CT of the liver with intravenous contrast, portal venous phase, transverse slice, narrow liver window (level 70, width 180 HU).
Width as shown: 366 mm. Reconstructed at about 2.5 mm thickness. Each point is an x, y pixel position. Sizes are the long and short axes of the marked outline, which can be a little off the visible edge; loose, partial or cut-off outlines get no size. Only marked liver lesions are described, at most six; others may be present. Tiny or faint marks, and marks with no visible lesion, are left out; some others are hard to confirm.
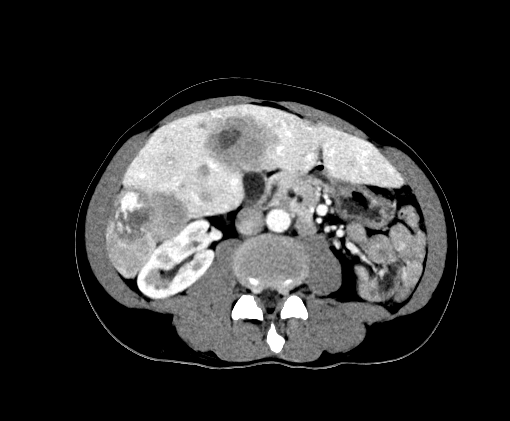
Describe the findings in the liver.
At least four marked liver lesions are seen on this slice. (1) 57 by 40 mm lesion in the right lobe, at (139, 215). (2) 48 by 38 mm lesion in the liver, at (240, 142). (3) Lesion, 9 mm, in the liver, at (204, 170). (4) 4 mm lesion in the liver, at (202, 125). Lesions 3 and 4 are too small to characterize.
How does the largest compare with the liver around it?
Lesion 1 enhances unevenly, from about 60 to 150 HU.